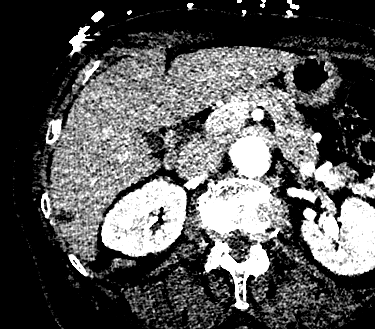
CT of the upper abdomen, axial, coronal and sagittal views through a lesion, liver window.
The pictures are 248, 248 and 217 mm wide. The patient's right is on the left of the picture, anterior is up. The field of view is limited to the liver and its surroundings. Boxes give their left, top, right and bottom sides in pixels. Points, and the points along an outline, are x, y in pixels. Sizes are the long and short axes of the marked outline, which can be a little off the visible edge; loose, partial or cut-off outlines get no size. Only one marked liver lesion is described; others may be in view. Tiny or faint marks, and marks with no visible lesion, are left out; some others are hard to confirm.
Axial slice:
This slice shows an ovoid hypoattenuating focal lesion in the right liver lobe, about 12 by 8 mm. Its attenuation is about 25 HU; the adjacent liver is about 100 HU. It is well circumscribed. Location on the image: left=55, top=210, right=72, bottom=221.
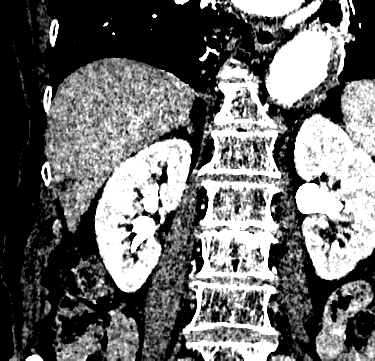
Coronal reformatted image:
13 by 8 mm. Its bounding box is left=55, top=179, right=73, bottom=190.
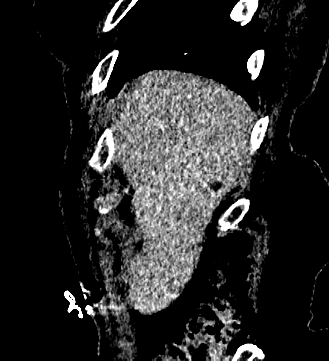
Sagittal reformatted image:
8 mm. Location on the image: left=210, top=180, right=221, bottom=190.
IMPRESSION: The lesion spans 13 mm transverse, 8 mm anteroposterior and 8 mm craniocaudal, volume about 0.38 mL.